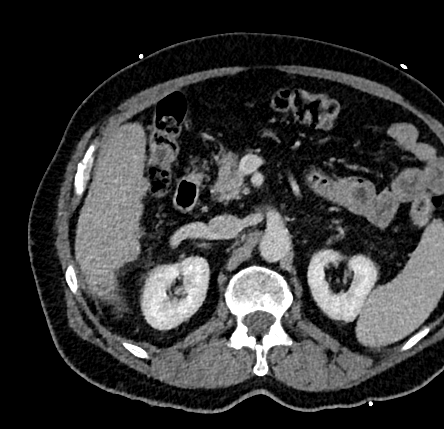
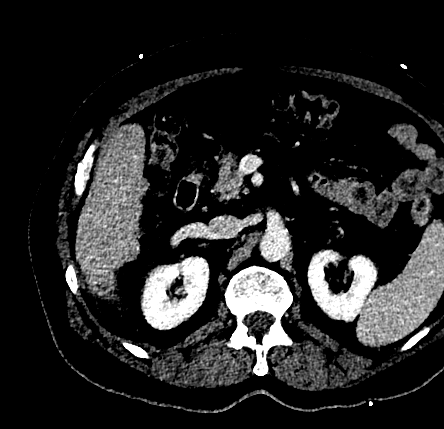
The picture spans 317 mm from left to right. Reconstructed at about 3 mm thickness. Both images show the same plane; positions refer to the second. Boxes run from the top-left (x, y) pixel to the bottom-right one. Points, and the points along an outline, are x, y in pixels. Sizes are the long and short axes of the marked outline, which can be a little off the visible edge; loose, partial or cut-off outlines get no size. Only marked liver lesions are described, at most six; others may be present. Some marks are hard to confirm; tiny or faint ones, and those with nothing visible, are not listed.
Abdominal CT, portal venous phase, axial image, soft-tissue window, then liver window.
{"findings": "A hypoattenuating, poorly enhancing lesion is seen in the right hepatic lobe, toward the back. It is larger on the slices above.", "appearance": "It measures about 55 HU against about 85 HU in the liver around it.", "position": "(104, 288).", "impression": "Hypoattenuating, poorly enhancing lesion in the right hepatic lobe."}